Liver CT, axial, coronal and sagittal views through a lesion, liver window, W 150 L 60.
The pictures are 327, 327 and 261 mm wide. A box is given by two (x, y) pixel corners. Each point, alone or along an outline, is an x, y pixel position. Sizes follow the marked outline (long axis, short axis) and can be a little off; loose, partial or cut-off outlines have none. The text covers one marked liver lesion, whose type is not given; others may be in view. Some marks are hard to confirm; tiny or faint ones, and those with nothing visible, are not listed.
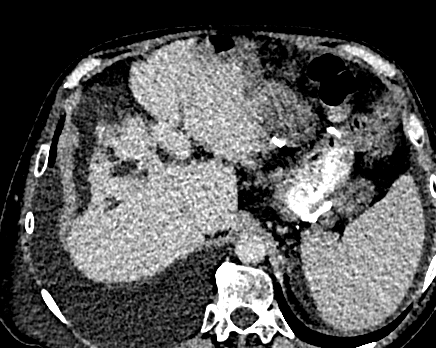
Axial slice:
This slice shows a heterogeneous lesion in the right hepatic lobe. Its attenuation is heterogeneous, from about 15 to 105 HU. It lies at (114, 170).
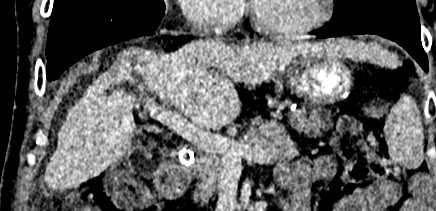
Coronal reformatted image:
Location on the image: (124, 79).
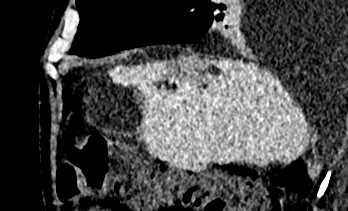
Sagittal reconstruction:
It lies at (180, 77).
Impression: Heterogeneous lesion in the right hepatic lobe.